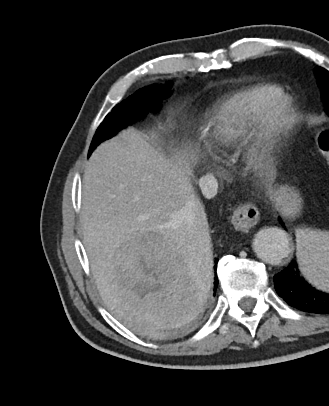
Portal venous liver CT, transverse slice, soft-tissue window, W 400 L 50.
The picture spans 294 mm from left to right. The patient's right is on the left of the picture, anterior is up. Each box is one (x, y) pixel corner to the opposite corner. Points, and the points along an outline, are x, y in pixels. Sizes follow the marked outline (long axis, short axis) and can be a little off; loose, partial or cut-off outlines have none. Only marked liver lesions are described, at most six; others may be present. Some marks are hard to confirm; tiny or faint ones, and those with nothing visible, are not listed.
Findings: There is an oval hypoattenuating mass lesion in the right lobe, measuring about 9.0 x 6.7 cm. It is hypoattenuating to the liver parenchyma by about 20 HU (75 versus 95 HU). Position: (114, 231) to (197, 323).
Impression: Oval hypoattenuating mass lesion, 9.0 cm, in the right lobe.